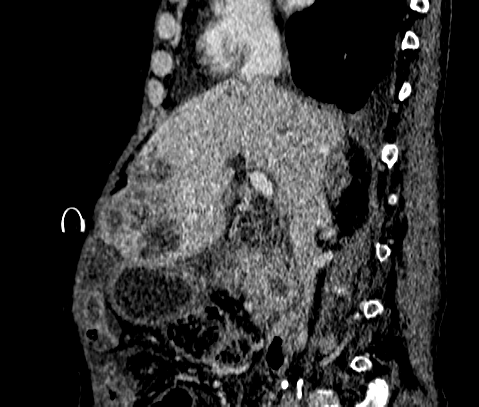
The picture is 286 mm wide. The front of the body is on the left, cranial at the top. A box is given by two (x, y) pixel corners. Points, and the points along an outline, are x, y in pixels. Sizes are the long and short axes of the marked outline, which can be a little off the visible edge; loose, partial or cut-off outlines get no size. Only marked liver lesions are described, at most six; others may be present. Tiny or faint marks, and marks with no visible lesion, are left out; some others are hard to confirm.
Portal venous liver CT, sagittal reformat, liver window.
This plane shows a lobulated hypoattenuating lesion in the left lobe, about 62 x 40 mm overall. Its attenuation is about 65 HU; the adjacent liver is about 100 HU. It enhances only in part, measuring from about 25 to 100 HU. It could be a cluster of lesions or two adjacent lesions that have merged. Outline: (151, 157) (164, 159) (171, 167) (170, 176) (163, 186) (162, 211) (165, 216) (172, 219) (179, 240) (176, 250) (165, 260) (145, 260) (137, 257) (132, 245) (126, 245) (109, 237) (101, 225) (104, 207) (124, 190) (132, 164) (140, 159) (150, 159).